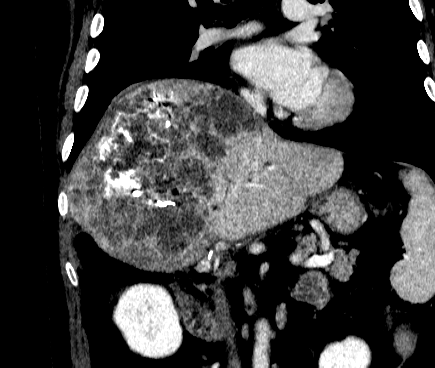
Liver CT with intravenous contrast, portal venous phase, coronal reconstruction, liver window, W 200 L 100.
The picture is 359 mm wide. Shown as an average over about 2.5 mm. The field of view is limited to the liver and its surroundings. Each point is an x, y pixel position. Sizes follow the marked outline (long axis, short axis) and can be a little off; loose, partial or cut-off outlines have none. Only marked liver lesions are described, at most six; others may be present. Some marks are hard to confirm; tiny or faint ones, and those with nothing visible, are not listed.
This plane shows at least two marked areas that join into one lesion outside it. (1a) Large lobulated heterogeneous part, mostly in the right hepatic lobe, subcapsular, at (147, 172). (1b) 0.5 cm hypoattenuating part in the right liver lobe, at (149, 258). Part 1a is heterogeneous, ranging from about 35 to 165 HU. It could be a cluster of lesions or two adjacent lesions that have merged.